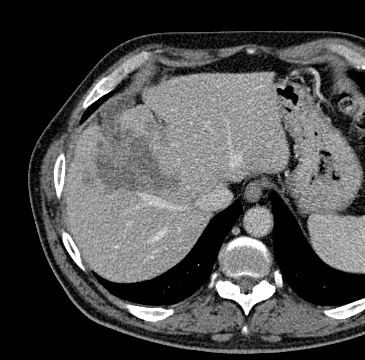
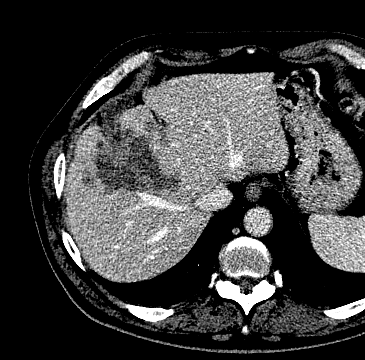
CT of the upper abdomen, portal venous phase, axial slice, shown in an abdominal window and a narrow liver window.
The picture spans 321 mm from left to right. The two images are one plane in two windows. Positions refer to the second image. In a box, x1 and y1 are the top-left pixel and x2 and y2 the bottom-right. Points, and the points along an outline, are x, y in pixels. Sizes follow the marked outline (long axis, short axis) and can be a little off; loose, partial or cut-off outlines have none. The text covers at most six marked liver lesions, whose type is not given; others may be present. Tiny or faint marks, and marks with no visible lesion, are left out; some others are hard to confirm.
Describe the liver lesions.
This slice shows two marked liver lesions. (1) Large hypoattenuating, poorly enhancing mass, mainly in the right lobe, at (130, 165). (2) Hypoattenuating lesion, in the right hepatic lobe, at (100, 144).
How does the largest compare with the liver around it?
Lesion 1 measures about 50 HU against about 95 HU in the liver around it. It could be a cluster of lesions or two adjacent lesions that have merged.